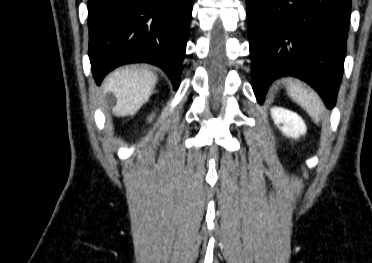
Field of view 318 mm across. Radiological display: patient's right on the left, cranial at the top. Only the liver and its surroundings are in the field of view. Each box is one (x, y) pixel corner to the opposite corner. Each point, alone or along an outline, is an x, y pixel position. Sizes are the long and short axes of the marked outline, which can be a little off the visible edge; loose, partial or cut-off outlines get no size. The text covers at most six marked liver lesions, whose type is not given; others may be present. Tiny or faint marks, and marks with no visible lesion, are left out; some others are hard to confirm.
CT of the liver with intravenous contrast, portal venous phase, coronal reformatted image, soft-tissue window, W 360 L 60.
FINDINGS: A hypoattenuating lesion is seen in the right liver lobe; it measures about 14 by 10 mm on this plane. Its attenuation is about 25 HU; the adjacent liver is about 140 HU. Its margin is well defined. Location on the image: (105, 92) to (116, 107).
Summary: Hypoattenuating lesion, 1.4 cm, in the right liver lobe.